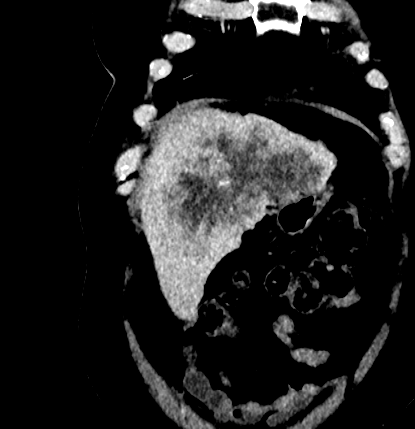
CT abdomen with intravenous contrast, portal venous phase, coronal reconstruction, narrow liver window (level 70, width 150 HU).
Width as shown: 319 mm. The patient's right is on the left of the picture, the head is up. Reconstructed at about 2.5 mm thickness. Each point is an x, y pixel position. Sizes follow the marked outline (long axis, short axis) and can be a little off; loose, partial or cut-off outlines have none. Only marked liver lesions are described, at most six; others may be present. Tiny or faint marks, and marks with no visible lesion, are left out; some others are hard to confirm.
Description: Lobulated hypoattenuating mass in the left liver lobe, about 12.6 x 7.5 cm overall. Its attenuation is about 55 HU; the adjacent liver is about 100 HU. It is partially enhancing, ranging from about 25 to 90 HU. It may consist of adjoining lesions.
Conclusion: Lobulated hypoattenuating mass in the left liver lobe, 12.6 cm on this plane.